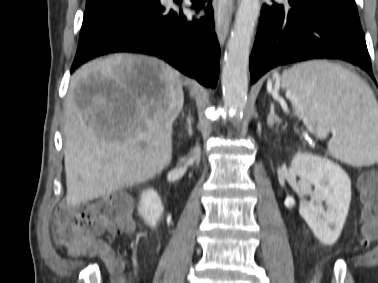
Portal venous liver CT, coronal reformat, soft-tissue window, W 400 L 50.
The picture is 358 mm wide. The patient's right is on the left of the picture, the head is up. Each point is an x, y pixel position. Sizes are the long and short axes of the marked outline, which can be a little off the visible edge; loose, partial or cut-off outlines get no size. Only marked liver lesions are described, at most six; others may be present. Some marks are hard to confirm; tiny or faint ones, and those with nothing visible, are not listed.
One marked liver lesion appears as two separate parts on this plane. (1a) 94 x 86 mm hypoattenuating part in the right lobe, subcapsular, at (116, 108). (1b) Hypoattenuating part in the right liver lobe, at (142, 145). Part 1a's attenuation is about 50 HU; the adjacent liver is about 100 HU. It enhances only in part, measuring from about 25 to 80 HU.